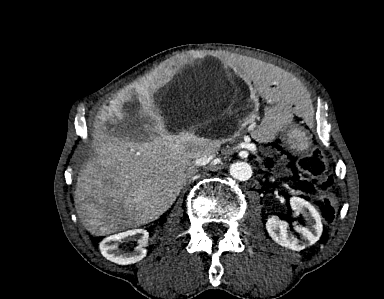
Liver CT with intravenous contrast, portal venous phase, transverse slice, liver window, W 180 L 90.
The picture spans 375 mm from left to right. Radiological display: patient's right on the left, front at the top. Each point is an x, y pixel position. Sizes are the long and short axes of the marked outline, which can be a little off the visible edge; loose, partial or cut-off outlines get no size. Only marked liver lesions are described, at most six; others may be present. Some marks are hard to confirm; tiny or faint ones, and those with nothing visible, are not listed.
Findings: This slice shows at least three marked liver lesions. (1) Large hypoattenuating mass lesion mostly in the left hepatic lobe, at (203, 94). (2) Hypoattenuating lesion, mainly in the right lobe, at (131, 124). (3) Hypoattenuating lesion in the liver, at (189, 147). Lesion 1's attenuation is about 35 HU; the adjacent liver is about 95 HU. It enhances only in part, measuring from about 25 to 90 HU.
Conclusion: Multiple liver lesions in both lobes. All are hypoattenuating to the liver.